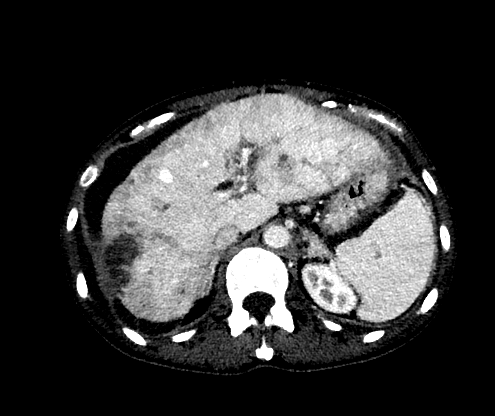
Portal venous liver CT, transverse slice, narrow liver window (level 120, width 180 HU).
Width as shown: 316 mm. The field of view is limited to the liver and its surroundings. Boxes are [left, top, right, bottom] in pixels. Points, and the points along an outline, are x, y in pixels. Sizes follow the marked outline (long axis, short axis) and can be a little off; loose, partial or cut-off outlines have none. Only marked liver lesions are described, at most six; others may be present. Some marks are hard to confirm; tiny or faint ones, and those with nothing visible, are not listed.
Findings: Two focal liver lesions are marked on this slice. (1) Hypoattenuating mass, in the right lobe, at (123, 249). (2) 2.0 x 1.4 cm oval hypoattenuating lesion in the liver, within [274, 154, 294, 183]. Lesion 1 measures about 65 HU against about 150 HU in the liver around it. It shows heterogeneous contrast enhancement, from about 40 to 110 HU.
Impression: Two liver lesions on this slice.